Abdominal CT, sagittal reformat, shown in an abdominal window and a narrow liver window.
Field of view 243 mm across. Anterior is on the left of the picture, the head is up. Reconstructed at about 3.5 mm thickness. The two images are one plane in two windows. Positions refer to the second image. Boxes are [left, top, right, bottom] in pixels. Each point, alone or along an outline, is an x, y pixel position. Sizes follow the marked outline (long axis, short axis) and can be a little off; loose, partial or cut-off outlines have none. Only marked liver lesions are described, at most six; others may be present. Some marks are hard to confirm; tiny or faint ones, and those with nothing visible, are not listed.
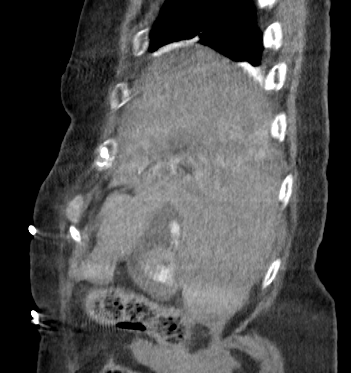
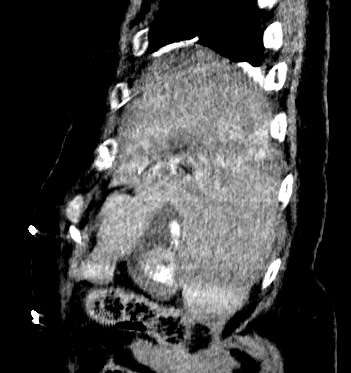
Findings: This plane shows a lesion in the right hepatic lobe. Location on the image: (188, 136).
Conclusion: Lesion in the right hepatic lobe.